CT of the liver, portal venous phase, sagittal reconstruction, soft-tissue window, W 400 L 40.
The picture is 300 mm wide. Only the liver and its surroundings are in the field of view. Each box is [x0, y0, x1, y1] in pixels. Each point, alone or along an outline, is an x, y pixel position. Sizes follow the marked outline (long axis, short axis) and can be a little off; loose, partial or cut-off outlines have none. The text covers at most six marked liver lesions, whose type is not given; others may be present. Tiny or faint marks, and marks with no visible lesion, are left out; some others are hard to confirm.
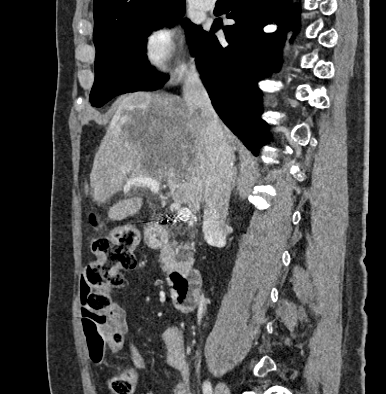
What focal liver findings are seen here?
There is a hypoattenuating mass lesion in the liver, measuring about 7.8 x 6.7 cm.
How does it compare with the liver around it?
It measures about 45 HU against about 90 HU in the liver around it. It enhances only in part, measuring from about 20 to 90 HU.
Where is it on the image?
Its bounding box is [116, 97, 209, 182].